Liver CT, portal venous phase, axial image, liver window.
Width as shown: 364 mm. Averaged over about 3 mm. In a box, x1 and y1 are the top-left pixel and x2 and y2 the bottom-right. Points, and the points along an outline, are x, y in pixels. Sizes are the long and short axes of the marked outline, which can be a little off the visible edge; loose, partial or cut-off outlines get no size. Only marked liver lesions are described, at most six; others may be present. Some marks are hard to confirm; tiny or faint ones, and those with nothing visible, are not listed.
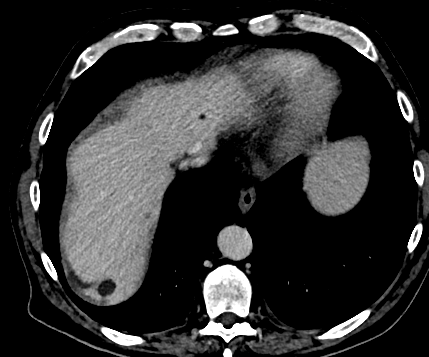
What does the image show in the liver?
This slice shows three marked liver lesions. (1) 16 x 13 mm hypoattenuating focal lesion in the right lobe, posteriorly, outline 106,279 110,279 115,286 111,293 103,296 98,292 97,289 98,285 103,280. (2) 6 mm hypoattenuating lesion in the left lobe, within x1=199 y1=113 x2=205 y2=119. (3) Hypoattenuating lesion, 3 mm, in the right hepatic lobe, within x1=146 y1=214 x2=149 y2=217. At this size, lesions 2 and 3 are too small to characterize.
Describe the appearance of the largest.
Lesion 1's attenuation is about 10 HU; the adjacent liver is about 105 HU. It is well defined.